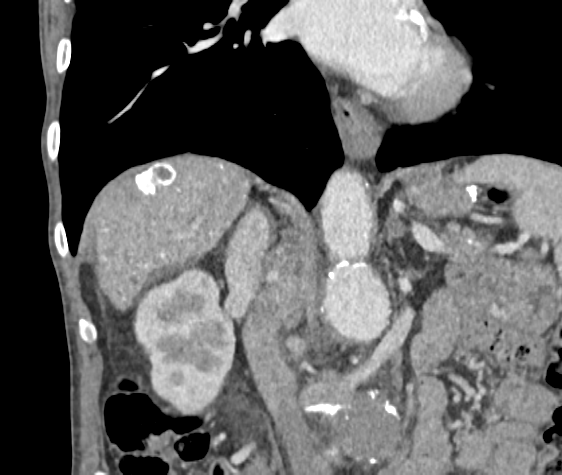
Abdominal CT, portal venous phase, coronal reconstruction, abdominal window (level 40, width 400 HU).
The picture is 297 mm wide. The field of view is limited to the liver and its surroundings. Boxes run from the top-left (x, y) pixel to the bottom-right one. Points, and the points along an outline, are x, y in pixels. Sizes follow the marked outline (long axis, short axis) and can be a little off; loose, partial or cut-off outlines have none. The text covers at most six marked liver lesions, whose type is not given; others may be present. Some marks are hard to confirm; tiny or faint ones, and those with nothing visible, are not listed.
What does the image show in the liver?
There is a hyperattenuating lesion in the right hepatic lobe, subcapsular, measuring about 22 x 17 mm.
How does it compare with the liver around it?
It measures about 215 HU against about 90 HU in the liver around it. It contains markedly hyperattenuating material (over 500 HU) at (142, 180).
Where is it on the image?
Its bounding box is (134, 163) to (172, 196).